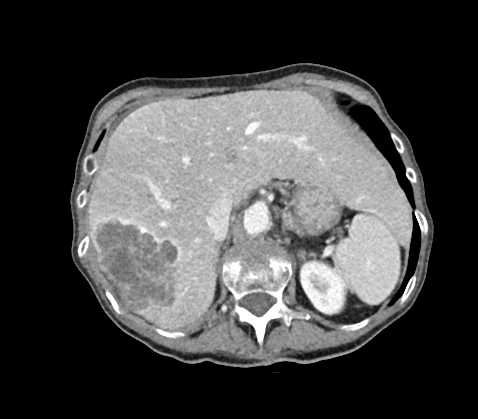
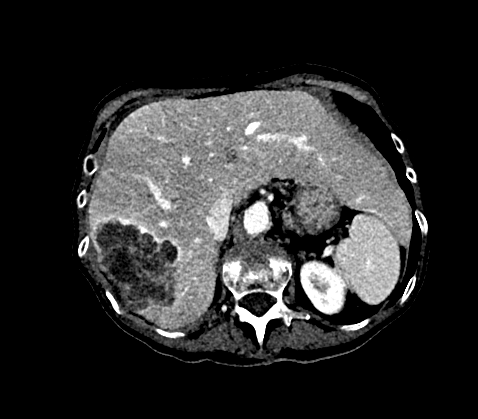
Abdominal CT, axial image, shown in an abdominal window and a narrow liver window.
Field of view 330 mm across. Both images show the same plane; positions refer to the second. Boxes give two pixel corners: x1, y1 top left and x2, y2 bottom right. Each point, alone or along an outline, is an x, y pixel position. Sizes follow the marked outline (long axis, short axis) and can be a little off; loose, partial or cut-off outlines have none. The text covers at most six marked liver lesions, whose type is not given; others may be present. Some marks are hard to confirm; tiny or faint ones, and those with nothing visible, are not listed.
FINDINGS: This slice shows an oval hypoattenuating lesion in the right hepatic lobe, about 73 x 51 mm. It measures about 65 HU against about 140 HU in the liver around it. It is heterogeneous, ranging from about 35 to 105 HU. Its margin is well defined. Its outline runs through 110,222 135,226 141,232 151,235 156,240 168,241 175,247 176,256 172,265 175,272 174,300 171,304 142,308 131,305 122,299 101,263 100,252 96,242 98,228.
Summary: Oval hypoattenuating lesion in the right hepatic lobe, 7.3 cm on this slice.